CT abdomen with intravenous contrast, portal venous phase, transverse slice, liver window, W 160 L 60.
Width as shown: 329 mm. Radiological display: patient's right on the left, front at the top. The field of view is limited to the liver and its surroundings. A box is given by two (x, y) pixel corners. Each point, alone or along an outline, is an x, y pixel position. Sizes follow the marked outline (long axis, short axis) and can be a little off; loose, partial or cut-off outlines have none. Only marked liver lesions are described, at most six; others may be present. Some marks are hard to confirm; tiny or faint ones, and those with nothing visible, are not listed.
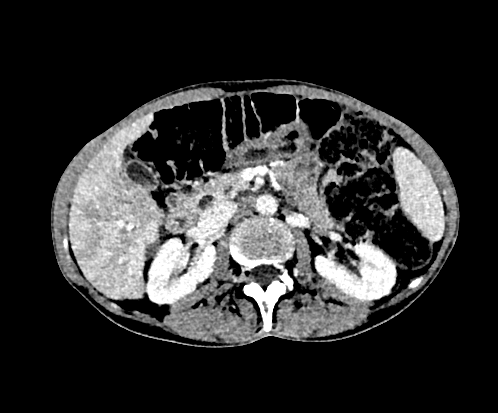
On this image: There is a hypoattenuating lesion in the right lobe. It is larger on the slices above. Location on the image: (150, 249).
Conclusion: Hypoattenuating lesion in the right lobe on this slice.